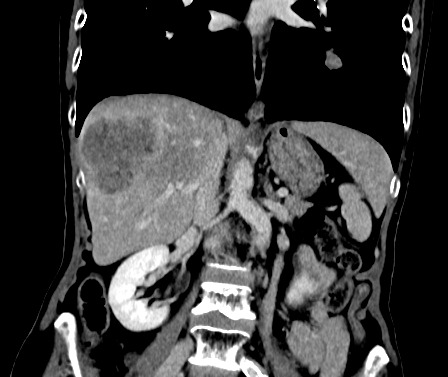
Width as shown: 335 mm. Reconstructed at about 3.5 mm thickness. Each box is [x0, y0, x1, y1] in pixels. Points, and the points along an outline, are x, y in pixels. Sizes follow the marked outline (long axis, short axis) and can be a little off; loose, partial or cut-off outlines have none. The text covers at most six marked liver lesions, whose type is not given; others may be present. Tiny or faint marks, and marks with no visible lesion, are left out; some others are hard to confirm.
Portal venous abdominal CT, coronal reconstruction, liver window.
- Findings: Hypoattenuating mass in the right hepatic lobe, about 64 by 50 mm.
- Appearance: Its attenuation is about 65 HU; the adjacent liver is about 90 HU.
- Position: It lies within [82, 118, 155, 193].
- Impression: Hypoattenuating mass in the right hepatic lobe, up to 6.4 cm here.